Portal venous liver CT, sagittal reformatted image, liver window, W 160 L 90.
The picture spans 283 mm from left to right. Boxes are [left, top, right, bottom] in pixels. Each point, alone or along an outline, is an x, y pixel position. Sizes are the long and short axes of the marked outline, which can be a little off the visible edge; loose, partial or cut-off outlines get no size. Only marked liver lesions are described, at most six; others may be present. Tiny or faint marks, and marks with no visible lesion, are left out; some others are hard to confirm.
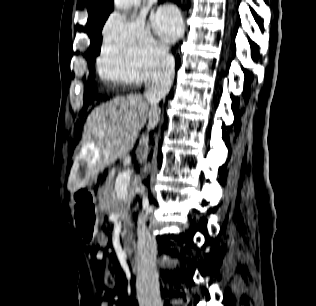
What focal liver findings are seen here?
This plane shows a hypoattenuating lesion in the left liver lobe.
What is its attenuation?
It measures about 85 HU against about 110 HU in the liver around it. Its outline is notched, as when neighboring lesions touch.
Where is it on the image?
It lies at (90, 153).